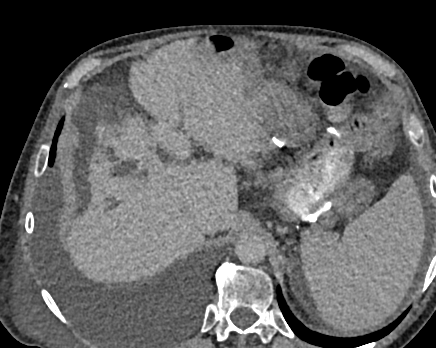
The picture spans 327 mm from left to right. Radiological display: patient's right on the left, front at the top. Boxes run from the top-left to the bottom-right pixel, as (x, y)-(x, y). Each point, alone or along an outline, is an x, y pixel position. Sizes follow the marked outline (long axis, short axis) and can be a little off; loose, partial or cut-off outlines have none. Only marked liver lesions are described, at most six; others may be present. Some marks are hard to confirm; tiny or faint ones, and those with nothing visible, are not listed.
CT abdomen, transverse slice, abdominal window (level 60, width 360 HU).
Findings: There is a heterogeneous mass lesion in the right liver lobe. It is heterogeneous, ranging from about 15 to 105 HU. Location on the image: (114, 170).
Conclusion: Heterogeneous mass lesion in the right liver lobe.